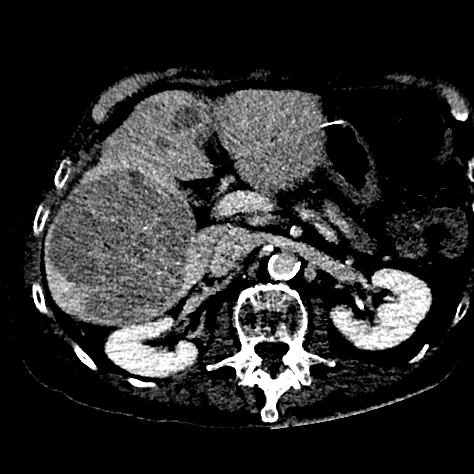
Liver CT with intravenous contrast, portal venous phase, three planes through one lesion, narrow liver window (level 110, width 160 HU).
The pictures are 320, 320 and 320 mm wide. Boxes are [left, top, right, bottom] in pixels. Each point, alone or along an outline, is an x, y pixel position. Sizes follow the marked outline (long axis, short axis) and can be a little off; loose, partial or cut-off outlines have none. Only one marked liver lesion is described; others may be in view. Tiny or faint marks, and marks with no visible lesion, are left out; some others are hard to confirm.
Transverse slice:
Hypoattenuating focal lesion in the liver, about 20 by 16 mm. It is hypoattenuating to the liver parenchyma by about 30 HU (80 versus 110 HU). Position: [173, 106, 199, 130].
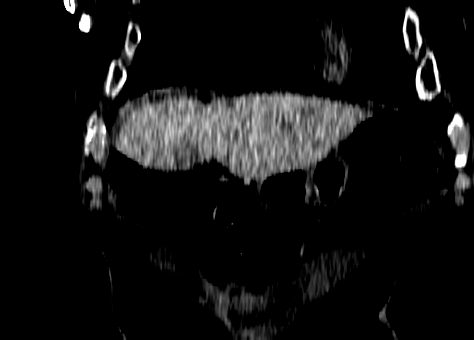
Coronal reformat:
21 by 17 mm. Position: [174, 141, 199, 165].
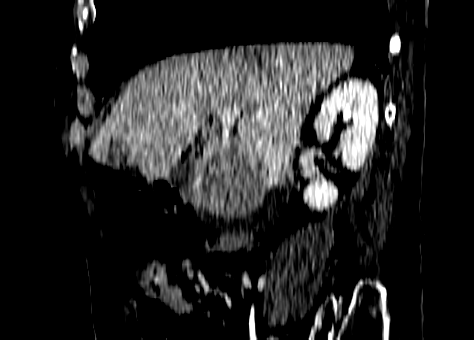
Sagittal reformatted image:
20 by 16 mm. Position: [105, 141, 129, 165].
IMPRESSION: The lesion is 1.8 x 1.9 x 1.8 cm in extent (transverse x anteroposterior x craniocaudal), about 3.1 mL.